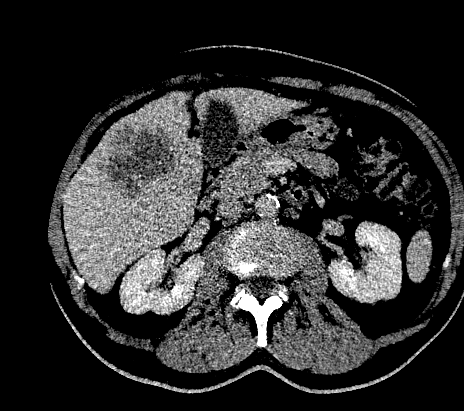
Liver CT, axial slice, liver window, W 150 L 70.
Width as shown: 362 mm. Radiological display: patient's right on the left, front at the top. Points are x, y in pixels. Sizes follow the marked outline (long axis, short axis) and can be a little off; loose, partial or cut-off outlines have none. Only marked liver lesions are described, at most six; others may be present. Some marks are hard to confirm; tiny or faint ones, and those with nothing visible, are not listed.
On this image: Hypoattenuating lesion mostly in the right hepatic lobe. This slice passes near its lower end. It is hypoattenuating to the liver parenchyma by about 35 HU (45 versus 80 HU). Position: (138, 158).
IMPRESSION: Hypoattenuating lesion mostly in the right hepatic lobe.